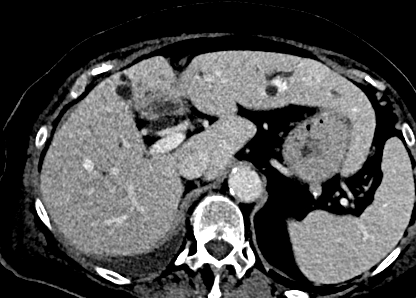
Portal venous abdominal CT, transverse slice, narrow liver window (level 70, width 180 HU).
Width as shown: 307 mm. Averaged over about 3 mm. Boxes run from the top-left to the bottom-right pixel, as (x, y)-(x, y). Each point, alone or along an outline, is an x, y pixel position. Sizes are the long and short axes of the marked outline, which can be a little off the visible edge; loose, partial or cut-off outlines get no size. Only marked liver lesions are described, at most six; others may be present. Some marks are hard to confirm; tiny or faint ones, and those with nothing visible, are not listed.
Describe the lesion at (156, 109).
Hypoattenuating lesion in the liver. It is larger on the slices above. It measures about 30 HU against about 70 HU in the liver around it.
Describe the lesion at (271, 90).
Hypoattenuating lesion in the left hepatic lobe. This slice passes near its lower end.
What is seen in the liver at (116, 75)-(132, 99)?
Hypoattenuating focal lesion in the liver, about 19 x 12 mm. Its attenuation is about 5 HU; the adjacent liver is about 85 HU. It is well circumscribed.